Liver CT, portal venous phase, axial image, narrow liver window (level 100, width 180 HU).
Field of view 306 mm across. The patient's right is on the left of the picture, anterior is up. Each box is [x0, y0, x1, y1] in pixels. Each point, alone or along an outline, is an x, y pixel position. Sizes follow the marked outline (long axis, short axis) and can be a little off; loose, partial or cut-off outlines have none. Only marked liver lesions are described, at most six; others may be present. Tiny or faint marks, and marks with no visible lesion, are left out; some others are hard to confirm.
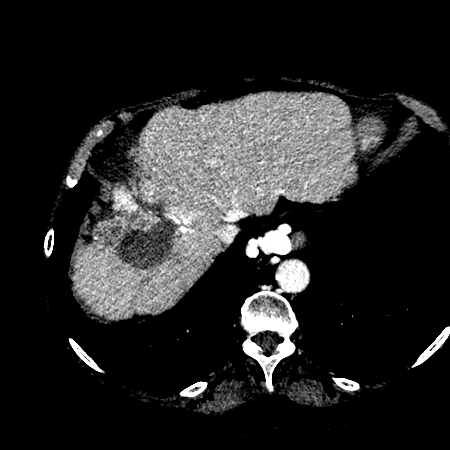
Description: A poorly enhancing, hypoattenuating lesion is seen in the right lobe; it measures about 49 by 29 mm on this slice. It measures about 55 HU against about 120 HU in the liver around it. It lies within [104, 218, 175, 268].
Summary: Poorly enhancing, hypoattenuating lesion in the right lobe, 4.9 cm on this slice.